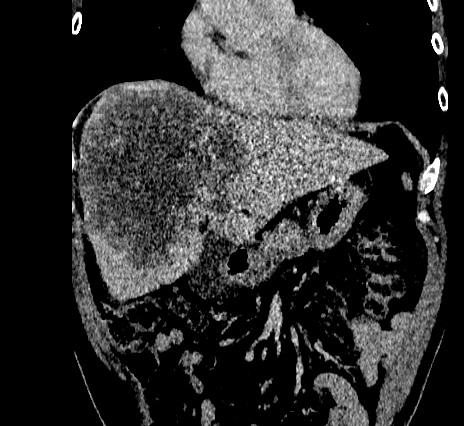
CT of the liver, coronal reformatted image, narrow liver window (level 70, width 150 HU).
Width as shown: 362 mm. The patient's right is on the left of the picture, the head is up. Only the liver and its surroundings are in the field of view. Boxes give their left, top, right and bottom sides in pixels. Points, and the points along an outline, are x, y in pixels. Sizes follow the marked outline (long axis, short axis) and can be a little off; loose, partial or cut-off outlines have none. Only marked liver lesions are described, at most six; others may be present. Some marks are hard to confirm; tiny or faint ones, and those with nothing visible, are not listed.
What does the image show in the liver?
There is a large hypoattenuating mass mostly in the right hepatic lobe, abutting the liver capsule.
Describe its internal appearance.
Its attenuation is about 40 HU; the adjacent liver is about 75 HU.
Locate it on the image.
Location on the image: (180, 153).